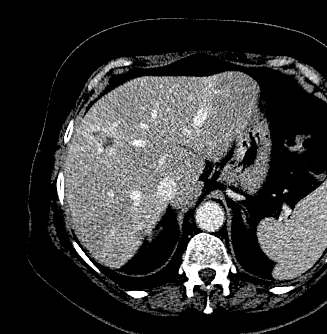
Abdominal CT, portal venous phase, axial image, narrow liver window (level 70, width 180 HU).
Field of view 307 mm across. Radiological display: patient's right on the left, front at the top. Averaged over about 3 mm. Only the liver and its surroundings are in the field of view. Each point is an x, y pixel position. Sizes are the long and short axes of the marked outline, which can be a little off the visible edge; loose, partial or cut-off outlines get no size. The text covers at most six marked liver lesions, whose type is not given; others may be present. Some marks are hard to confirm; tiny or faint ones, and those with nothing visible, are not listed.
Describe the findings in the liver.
This slice shows at least two marked liver lesions. (1) 13 x 11 mm rounded hypoattenuating, poorly enhancing focal lesion in the right liver lobe, at (107, 142). (2) Hypoattenuating focal lesion in the right hepatic lobe, at (97, 134).
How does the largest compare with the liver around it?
Lesion 1's attenuation is about 45 HU; the adjacent liver is about 95 HU.